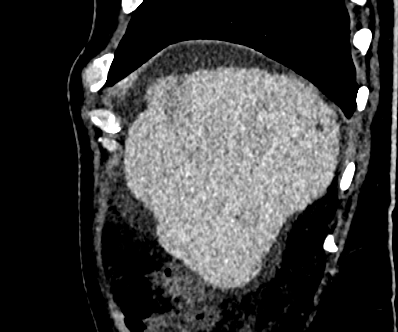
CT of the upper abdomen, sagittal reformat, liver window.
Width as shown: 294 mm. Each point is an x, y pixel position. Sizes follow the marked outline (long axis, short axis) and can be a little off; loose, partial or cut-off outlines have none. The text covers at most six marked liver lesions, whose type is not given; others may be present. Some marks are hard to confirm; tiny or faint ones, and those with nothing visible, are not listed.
Findings: Two marked liver lesions are seen on this plane. (1) Faintly hypoattenuating lesion in the right liver lobe, at (171, 98). (2) 7 mm hypoattenuating lesion in the right hepatic lobe, posteriorly, at (318, 127). At this size, lesion 2 is too small to characterize. Lesion 1 is hypoattenuating to the liver parenchyma by about 15 HU (65 versus 80 HU).
Summary: Two liver lesions in the right lobe on this plane.